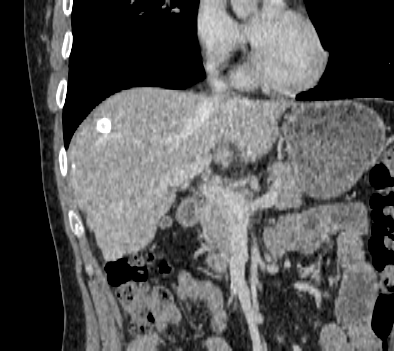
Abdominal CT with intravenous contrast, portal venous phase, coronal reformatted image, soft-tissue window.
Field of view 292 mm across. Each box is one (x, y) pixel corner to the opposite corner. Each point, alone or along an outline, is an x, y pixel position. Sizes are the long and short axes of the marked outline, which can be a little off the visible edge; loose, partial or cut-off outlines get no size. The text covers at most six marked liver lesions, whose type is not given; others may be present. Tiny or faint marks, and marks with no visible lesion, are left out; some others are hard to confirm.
On this image: This plane shows a markedly hyperattenuating lesion in the right lobe, about 1.2 x 1.2 cm. It contains markedly hyperattenuating material (over 500 HU) at (107, 123). Outline: 99,119 108,119 110,121 109,131 98,131 96,124.
Summary: Markedly hyperattenuating lesion, 1.2 cm, in the right lobe.